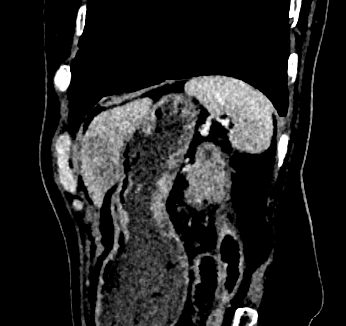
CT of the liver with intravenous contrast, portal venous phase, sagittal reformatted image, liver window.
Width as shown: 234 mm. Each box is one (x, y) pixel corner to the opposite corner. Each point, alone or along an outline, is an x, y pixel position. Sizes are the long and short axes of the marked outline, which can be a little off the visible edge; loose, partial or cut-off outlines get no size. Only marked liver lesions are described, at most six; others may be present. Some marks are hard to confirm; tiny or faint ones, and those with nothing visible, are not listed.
Description: Lobulated slightly hypoattenuating mass in the left liver lobe, about 35 x 16 mm overall. Its attenuation is about 75 HU; the adjacent liver is about 90 HU. It could be a cluster of lesions or two adjacent lesions that have merged. It lies within (87, 136) to (117, 185).
Conclusion: Lobulated slightly hypoattenuating mass in the left liver lobe, 3.5 cm on this plane.